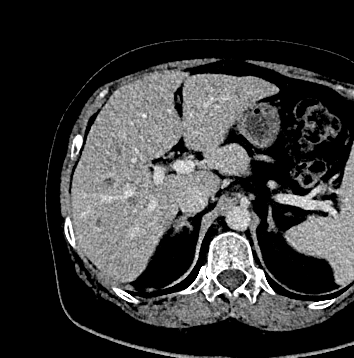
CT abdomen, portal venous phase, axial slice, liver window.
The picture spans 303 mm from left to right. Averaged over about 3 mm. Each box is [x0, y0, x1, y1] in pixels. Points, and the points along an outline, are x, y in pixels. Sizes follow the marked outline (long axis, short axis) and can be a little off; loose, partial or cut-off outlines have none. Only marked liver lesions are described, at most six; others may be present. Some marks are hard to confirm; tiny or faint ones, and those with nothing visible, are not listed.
FINDINGS: At least three marked liver lesions are seen on this slice. (1) Hypoattenuating focal lesion, 9 by 7 mm, in the right liver lobe, within [103, 178, 113, 185]. (2) Hypoattenuating lesion, 6 by 4 mm, in the right liver lobe, within [96, 219, 100, 225]. (3) 5 mm hypoattenuating lesion in the right lobe, within [129, 198, 134, 202]. At this size, lesions 2 and 3 are too small to characterize.
Impression: Multiple liver lesions in the right lobe, up to 9 mm here. All are hypoattenuating to the liver.